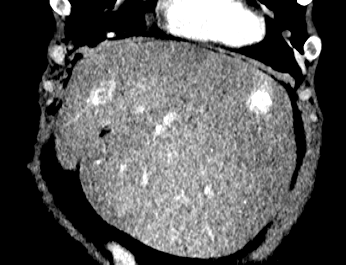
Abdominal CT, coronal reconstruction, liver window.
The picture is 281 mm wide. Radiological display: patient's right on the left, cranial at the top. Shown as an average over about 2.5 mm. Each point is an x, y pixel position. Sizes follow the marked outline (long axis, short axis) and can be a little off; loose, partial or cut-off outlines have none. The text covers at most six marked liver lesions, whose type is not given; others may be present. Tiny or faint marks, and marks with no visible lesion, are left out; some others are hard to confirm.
- Findings: Two focal liver lesions are marked on this plane. (1) 18 x 15 mm round hyperattenuating lesion in the liver, at (260, 99). (2) Faintly hyperattenuating lesion, in the liver, at (103, 94).
- Impression: Two liver lesions on this plane.